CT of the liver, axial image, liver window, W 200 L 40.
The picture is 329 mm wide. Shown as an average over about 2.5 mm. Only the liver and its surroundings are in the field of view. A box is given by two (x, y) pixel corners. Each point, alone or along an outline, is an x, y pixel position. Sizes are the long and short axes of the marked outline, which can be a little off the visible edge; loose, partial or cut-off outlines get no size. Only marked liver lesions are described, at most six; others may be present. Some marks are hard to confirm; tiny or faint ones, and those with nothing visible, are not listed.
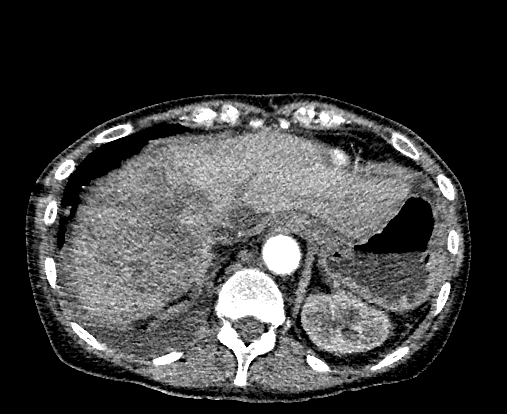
Findings: One marked liver lesion appears as two separate parts on this slice. (1a) Part in the liver, at (180, 199). This slice passes near its upper end. (1b) Part, in the liver, at (180, 252). It is larger on the slices below.